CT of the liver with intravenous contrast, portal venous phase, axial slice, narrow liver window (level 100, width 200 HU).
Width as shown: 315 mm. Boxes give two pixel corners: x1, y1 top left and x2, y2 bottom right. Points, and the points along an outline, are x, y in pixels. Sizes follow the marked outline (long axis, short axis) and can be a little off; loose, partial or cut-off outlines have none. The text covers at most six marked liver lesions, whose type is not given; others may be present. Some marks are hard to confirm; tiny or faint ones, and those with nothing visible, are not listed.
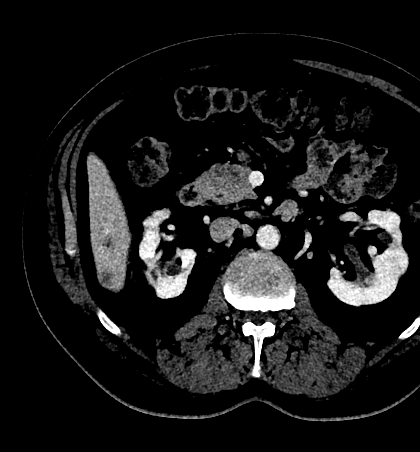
On this image: Two marked liver lesions are seen on this slice. (1) 10 by 9 mm rounded poorly enhancing, hypoattenuating lesion in the right lobe, subcapsular, within x1=100 y1=272 x2=111 y2=284. (2) 9 mm hypoattenuating lesion in the right liver lobe, within x1=103 y1=237 x2=113 y2=247. Lesion 1 measures about 55 HU against about 110 HU in the liver around it.
Summary: Two liver lesions in the right lobe, the largest 1.0 cm on this slice.